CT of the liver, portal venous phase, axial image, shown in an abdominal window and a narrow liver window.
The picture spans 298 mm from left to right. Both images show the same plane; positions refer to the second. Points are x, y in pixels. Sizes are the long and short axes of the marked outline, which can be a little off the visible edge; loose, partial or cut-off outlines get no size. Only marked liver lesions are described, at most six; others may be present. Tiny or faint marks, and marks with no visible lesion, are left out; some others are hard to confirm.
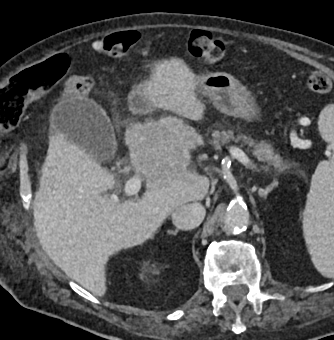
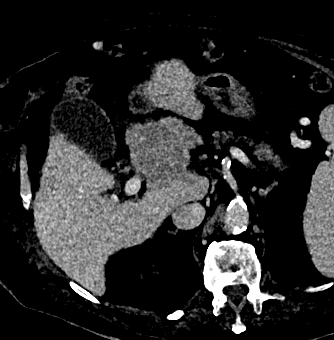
- Findings: A round hypoattenuating mass lesion is seen in the liver, subcapsular; it measures about 66 x 60 mm on this slice.
- Appearance: It measures about 85 HU against about 110 HU in the liver around it.
- Impression: Round hypoattenuating mass lesion, 6.6 cm, in the liver.